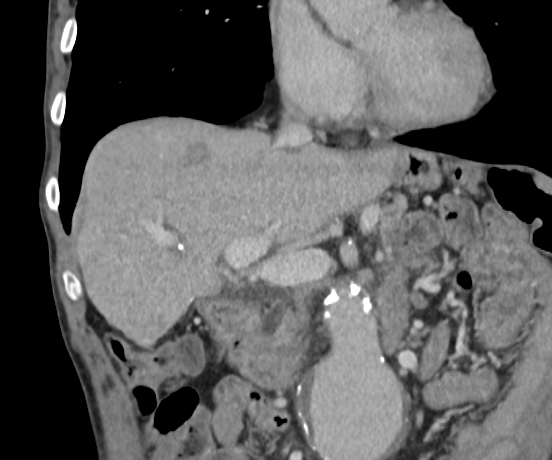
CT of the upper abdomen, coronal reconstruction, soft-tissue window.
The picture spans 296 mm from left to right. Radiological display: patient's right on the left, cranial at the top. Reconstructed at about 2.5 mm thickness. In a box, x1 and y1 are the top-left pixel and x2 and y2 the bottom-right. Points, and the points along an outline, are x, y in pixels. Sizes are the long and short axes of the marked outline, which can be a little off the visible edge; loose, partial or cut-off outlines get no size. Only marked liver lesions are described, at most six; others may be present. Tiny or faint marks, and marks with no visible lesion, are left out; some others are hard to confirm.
There is a round hypoattenuating lesion in the liver, measuring about 17 x 15 mm. It measures about 70 HU against about 95 HU in the liver around it. Location on the image: x1=182 y1=142 x2=210 y2=168.